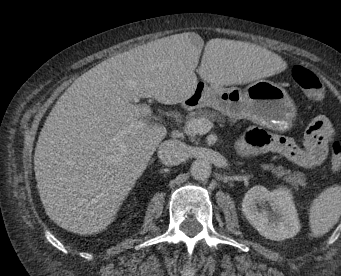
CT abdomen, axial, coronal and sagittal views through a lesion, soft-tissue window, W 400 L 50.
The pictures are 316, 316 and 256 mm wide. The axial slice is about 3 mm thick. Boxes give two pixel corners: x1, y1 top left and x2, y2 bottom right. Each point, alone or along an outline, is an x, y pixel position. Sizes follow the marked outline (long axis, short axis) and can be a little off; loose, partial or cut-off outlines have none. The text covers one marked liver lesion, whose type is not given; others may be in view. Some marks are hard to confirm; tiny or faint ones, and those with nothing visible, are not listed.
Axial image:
This slice shows an oval hypoattenuating lesion in the left liver lobe, about 12 x 9 mm. It is hypoattenuating to the liver parenchyma by about 25 HU (45 versus 70 HU). Outline: 190,34 194,34 199,38 199,43 197,45 195,45 191,42 189,38.
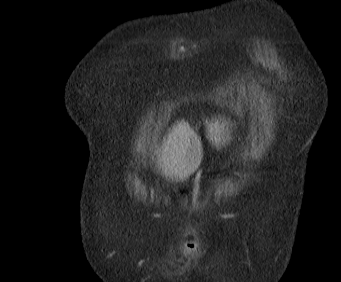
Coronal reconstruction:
Position: (193, 149).
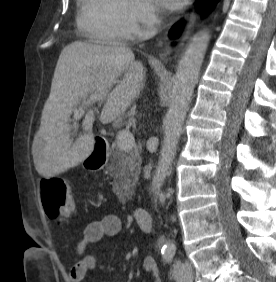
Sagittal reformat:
20 x 10 mm. Its edge follows 37,137 41,137 44,140 44,147 42,149 41,154 38,157 36,157 34,155 34,143.
Summary: Oval hypoattenuating lesion in the left liver lobe.